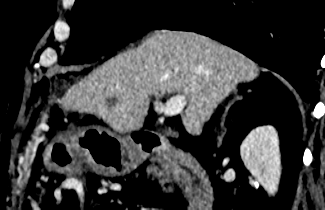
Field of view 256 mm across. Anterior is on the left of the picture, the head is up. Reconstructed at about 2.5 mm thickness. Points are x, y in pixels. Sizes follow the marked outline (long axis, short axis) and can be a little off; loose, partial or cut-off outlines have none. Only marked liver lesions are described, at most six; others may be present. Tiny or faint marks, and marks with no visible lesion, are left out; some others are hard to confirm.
Portal venous abdominal CT, sagittal reformatted image, narrow liver window (level 80, width 180 HU).
Description: A round poorly enhancing, hypoattenuating focal lesion is seen in the liver; it measures about 10 by 9 mm on this plane. Its attenuation is about 50 HU; the adjacent liver is about 100 HU. Position: (110, 102).
IMPRESSION: Round poorly enhancing, hypoattenuating focal lesion in the liver, up to 1.0 cm here.